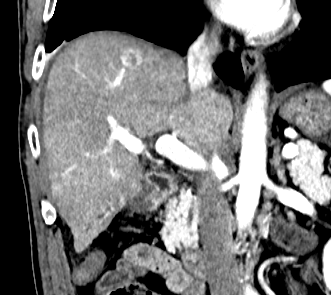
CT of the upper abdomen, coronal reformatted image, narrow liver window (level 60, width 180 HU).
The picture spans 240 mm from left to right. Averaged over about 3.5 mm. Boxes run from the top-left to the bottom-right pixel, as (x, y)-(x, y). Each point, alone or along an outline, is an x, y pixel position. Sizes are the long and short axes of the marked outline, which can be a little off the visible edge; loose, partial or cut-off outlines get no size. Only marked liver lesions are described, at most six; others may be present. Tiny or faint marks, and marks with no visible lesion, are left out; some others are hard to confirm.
Description: This plane shows a rounded hyperattenuating focal lesion in the right liver lobe, about 1.8 x 1.7 cm. Its attenuation is about 100 HU; the adjacent liver is about 75 HU. Its outline runs through (123, 48) (131, 48) (133, 51) (141, 52) (140, 63) (136, 68) (122, 67) (120, 62) (120, 54) (123, 51).
Summary: Rounded hyperattenuating focal lesion, 1.8 cm, in the right liver lobe.